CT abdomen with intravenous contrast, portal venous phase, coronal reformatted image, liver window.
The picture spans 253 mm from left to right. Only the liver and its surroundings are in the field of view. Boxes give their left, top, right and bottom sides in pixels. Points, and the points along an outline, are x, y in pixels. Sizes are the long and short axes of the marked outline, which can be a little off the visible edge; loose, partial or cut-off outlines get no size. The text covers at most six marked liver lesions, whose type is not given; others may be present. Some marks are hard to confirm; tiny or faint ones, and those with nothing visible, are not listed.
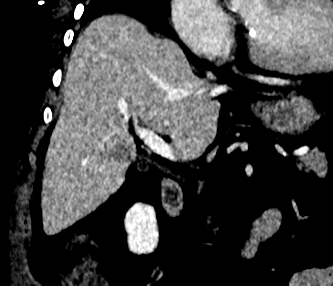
Description: There is a hypoattenuating lesion in the right hepatic lobe. Its attenuation is about 80 HU; the adjacent liver is about 115 HU. Position: (122, 153).
Conclusion: Hypoattenuating lesion in the right hepatic lobe on this plane.